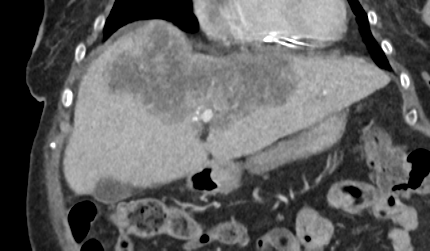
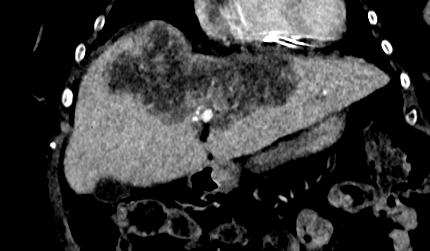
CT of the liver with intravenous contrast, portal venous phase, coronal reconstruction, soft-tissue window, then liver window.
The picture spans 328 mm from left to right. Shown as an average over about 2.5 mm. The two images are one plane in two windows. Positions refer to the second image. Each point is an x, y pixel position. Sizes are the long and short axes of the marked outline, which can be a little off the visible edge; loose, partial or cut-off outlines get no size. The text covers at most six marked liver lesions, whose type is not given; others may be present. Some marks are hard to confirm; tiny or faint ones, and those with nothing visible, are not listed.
Findings: Large lobulated hypoattenuating lesion in the liver. Its attenuation is about 55 HU; the adjacent liver is about 115 HU. It is partially enhancing, ranging from about 30 to 90 HU. It could be a cluster of lesions or two adjacent lesions that have merged. Position: (165, 76).
Conclusion: Large lobulated hypoattenuating lesion in the liver on this plane.